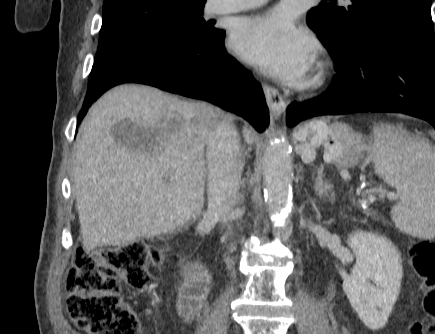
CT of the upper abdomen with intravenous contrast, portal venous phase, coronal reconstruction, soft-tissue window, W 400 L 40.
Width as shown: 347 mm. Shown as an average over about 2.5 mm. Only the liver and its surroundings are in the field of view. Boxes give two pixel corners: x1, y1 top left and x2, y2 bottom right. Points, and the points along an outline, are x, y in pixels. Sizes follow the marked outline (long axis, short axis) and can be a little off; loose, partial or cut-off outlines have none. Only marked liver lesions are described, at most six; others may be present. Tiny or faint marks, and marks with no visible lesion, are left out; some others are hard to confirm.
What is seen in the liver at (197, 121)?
Hypoattenuating focal lesion in the right hepatic lobe.
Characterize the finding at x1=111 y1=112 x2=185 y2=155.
Lobulated hypoattenuating, poorly enhancing mass in the right lobe, about 60 x 27 mm overall. It is hypoattenuating to the liver parenchyma by about 45 HU (40 versus 85 HU). Its outline is notched, as when neighboring lesions touch.